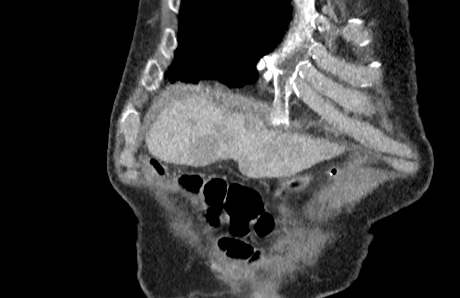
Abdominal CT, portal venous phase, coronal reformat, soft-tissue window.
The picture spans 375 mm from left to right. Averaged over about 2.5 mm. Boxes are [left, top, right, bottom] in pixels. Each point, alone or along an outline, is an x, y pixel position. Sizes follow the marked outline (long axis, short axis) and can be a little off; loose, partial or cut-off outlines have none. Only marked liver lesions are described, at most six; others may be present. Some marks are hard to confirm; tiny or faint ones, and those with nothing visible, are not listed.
On this image: Two focal liver lesions are marked on this plane. (1) 3.7 x 2.4 cm hypoattenuating lesion in the left lobe, outline 218,124 223,124 227,126 227,128 231,131 233,138 228,143 222,146 219,154 213,160 207,162 199,162 192,148 192,142 198,135 213,133 215,126. (2) Round hypoattenuating focal lesion, in the left liver lobe, at (251, 124). This plane passes near its edge. Lesion 1's attenuation is about 85 HU; the adjacent liver is about 115 HU.
IMPRESSION: Multiple liver lesions in the left lobe, up to 3.7 cm here.